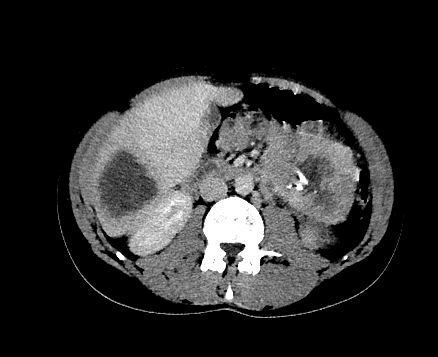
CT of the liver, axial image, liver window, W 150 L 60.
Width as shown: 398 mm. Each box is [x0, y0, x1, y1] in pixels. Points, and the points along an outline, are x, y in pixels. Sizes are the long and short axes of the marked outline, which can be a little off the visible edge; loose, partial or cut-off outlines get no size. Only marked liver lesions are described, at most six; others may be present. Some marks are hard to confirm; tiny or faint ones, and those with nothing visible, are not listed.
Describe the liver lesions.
Hypoattenuating lesion in the right liver lobe, about 65 x 56 mm.
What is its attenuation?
Its attenuation is about 30 HU; the adjacent liver is about 75 HU.
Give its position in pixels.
Position: [97, 150, 157, 219].